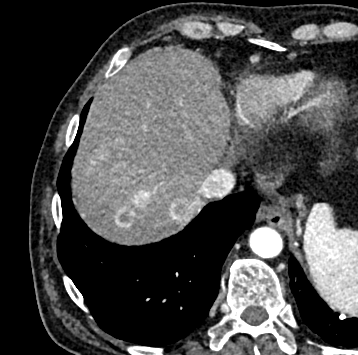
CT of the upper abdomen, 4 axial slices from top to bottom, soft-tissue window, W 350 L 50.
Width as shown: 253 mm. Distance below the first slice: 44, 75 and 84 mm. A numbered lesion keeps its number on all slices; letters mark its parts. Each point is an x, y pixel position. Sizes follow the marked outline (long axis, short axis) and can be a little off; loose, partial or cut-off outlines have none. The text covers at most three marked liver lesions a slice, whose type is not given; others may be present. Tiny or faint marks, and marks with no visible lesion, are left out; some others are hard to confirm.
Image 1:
Three focal liver lesions are marked on this slice. (1) Nearly isoattenuating lesion, in the right liver lobe, at (178, 208). (2) Hyperattenuating focal lesion, in the right hepatic lobe, at (142, 198). It is larger on the slices below. (3) Hypoattenuating lesion in the right lobe, at (124, 218). Lesion 1 measures about 80 HU against about 75 HU in the liver around it.
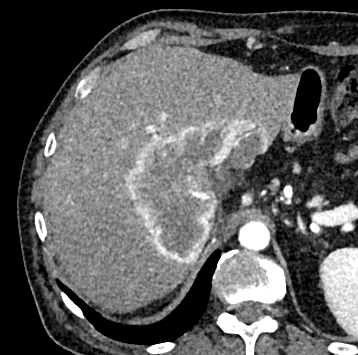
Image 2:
(2) This slice shows a large lesion in the liver. Its attenuation is heterogeneous, from about 25 to 110 HU. It could be a cluster of lesions or two adjacent lesions that have merged. It lies at (203, 161).
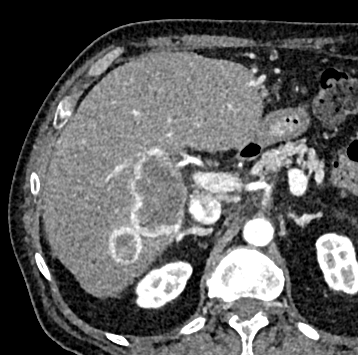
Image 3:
This slice shows two marked liver lesions. (2) Lesion, mainly in the right lobe, at (162, 193). (4) Almost isoattenuating focal lesion, in the right liver lobe, posteriorly, at (125, 246).
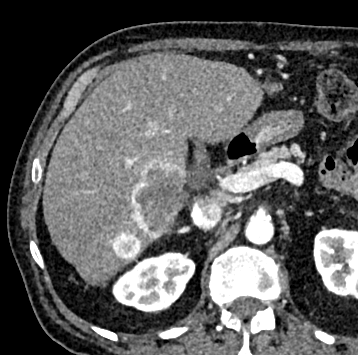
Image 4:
Three marked liver lesions are seen on this slice. (2) Hypoattenuating lesion mainly in the right lobe, at (158, 200). This slice passes near its lower end. (4) Hyperattenuating focal lesion in the right liver lobe, toward the back, at (126, 246). (5) 1.0 x 0.9 cm round hyperattenuating focal lesion in the liver, at (152, 128). Lesion 2's attenuation is about 55 HU; the adjacent liver is about 95 HU. Its attenuation is heterogeneous, from about 25 to 85 HU.
Impression: These slices show five marked liver lesions in both lobes.